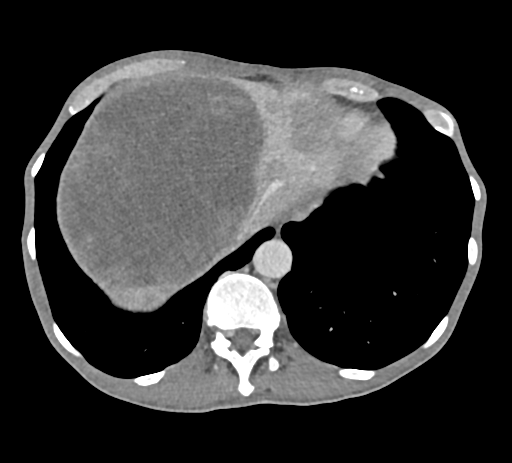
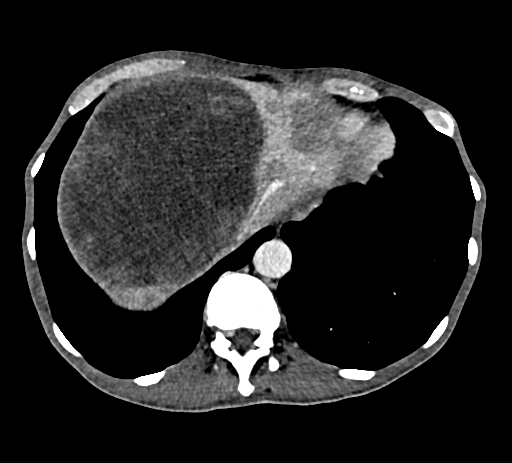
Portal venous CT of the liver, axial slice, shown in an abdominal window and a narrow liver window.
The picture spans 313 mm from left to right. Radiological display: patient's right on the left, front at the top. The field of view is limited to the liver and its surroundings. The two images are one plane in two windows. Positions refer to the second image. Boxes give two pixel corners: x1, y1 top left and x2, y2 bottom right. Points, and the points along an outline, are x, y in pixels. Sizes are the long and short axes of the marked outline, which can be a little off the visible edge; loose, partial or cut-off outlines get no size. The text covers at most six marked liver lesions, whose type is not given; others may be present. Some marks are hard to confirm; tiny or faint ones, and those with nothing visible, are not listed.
This slice shows at least three marked areas, which belong to at least two liver lesions. (1a) Large poorly enhancing, hypoattenuating part, in the liver, subcapsular, at (161, 178). (2) Hypoattenuating lesion, 37 by 31 mm, in the left liver lobe, within x1=289 y1=99 x2=336 y2=157. (1b) 14 by 11 mm hypoattenuating part in the liver, within x1=265 y1=161 x2=286 y2=178. Part 1a is hypoattenuating to the liver parenchyma by about 80 HU (35 versus 115 HU).